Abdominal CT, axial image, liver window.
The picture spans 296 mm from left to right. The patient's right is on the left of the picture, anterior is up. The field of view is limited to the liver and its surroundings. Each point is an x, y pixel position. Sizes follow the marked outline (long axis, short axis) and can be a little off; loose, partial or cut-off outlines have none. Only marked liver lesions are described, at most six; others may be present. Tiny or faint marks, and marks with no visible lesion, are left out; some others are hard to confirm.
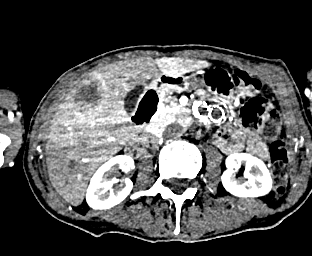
There is a hypoattenuating lesion in the right hepatic lobe. It measures about 55 HU against about 95 HU in the liver around it. It lies at (87, 95).